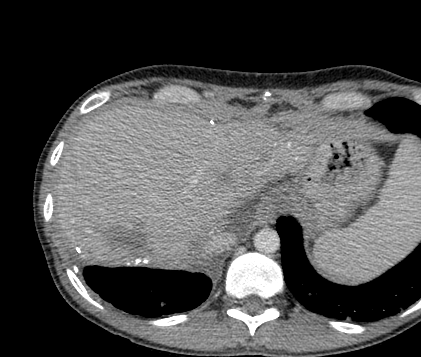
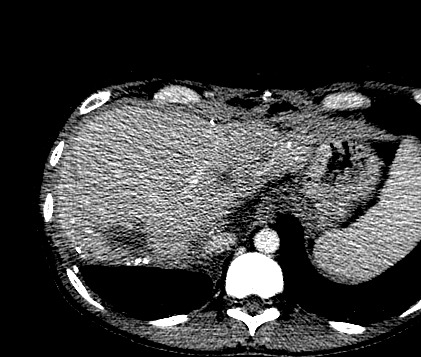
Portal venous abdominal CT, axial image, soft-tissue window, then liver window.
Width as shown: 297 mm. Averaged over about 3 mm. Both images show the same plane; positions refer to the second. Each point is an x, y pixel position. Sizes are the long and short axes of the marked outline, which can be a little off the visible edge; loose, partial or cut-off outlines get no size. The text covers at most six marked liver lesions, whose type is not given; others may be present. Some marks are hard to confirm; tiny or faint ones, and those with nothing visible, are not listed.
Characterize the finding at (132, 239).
Hypoattenuating, poorly enhancing mass lesion in the liver, about 3.5 x 2.4 cm. It is hypoattenuating to the liver parenchyma by about 40 HU (45 versus 85 HU).
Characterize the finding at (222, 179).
Poorly enhancing, hypoattenuating lesion in the liver. It measures about 55 HU against about 85 HU in the liver around it.